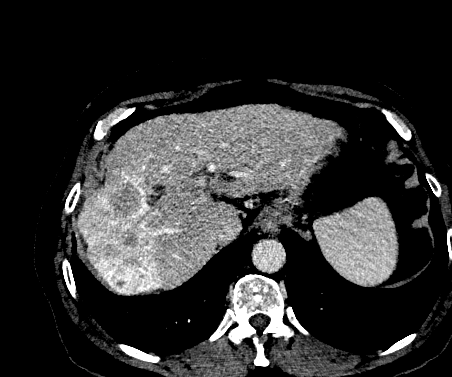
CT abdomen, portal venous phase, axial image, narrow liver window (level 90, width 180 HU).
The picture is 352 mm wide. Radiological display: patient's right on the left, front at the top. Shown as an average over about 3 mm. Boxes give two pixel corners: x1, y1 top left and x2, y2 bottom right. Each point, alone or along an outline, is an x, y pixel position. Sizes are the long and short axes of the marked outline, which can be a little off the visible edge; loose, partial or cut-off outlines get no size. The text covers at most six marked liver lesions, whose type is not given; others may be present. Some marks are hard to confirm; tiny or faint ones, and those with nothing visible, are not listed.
{"findings": "This slice shows at least two marked liver lesions. (1) 2.6 x 2.3 cm hypoattenuating lesion in the right hepatic lobe, within x1=109 y1=183 x2=138 y2=216. (2) Hypoattenuating lesion, 1.2 x 1.1 cm, in the right hepatic lobe, posteriorly, within x1=123 y1=232 x2=137 y2=245.", "appearance": "Lesion 1 is hypoattenuating to the liver parenchyma by about 25 HU (95 versus 120 HU).", "impression": "Multiple liver lesions in the right lobe, up to 2.6 cm here."}